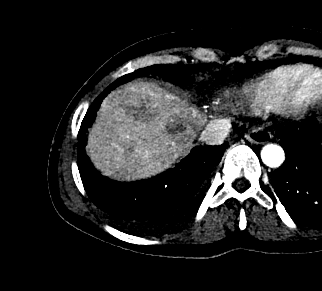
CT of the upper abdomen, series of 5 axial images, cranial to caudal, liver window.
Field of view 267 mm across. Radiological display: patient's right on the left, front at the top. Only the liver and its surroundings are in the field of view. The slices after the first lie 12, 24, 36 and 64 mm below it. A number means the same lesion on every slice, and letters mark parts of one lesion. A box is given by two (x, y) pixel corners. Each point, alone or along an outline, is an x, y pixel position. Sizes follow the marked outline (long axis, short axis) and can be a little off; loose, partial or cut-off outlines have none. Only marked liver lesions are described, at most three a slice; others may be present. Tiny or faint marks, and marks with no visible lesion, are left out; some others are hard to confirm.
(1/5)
Two focal liver lesions are marked on this slice. (1) Hypoattenuating mass, mostly in the right hepatic lobe, at (182, 128). (2) Hypoattenuating focal lesion, in the right lobe, toward the front, at (142, 111). Lesion 1 is hypoattenuating to the liver parenchyma by about 20 HU (85 versus 105 HU).
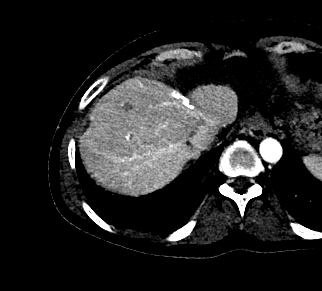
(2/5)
(2) This slice shows a hypoattenuating focal lesion in the right liver lobe, toward the front. This slice passes near its lower end. Location on the image: (126, 106).
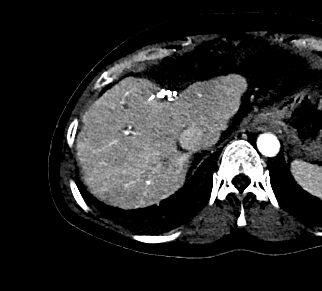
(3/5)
(3) Hypoattenuating lesion in the right liver lobe. This slice passes near its upper end. It lies at (165, 161).
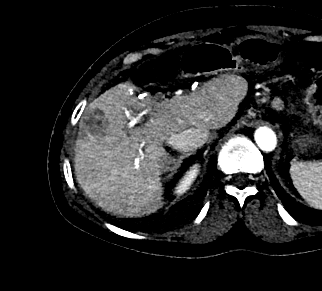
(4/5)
(4) A round hypoattenuating focal lesion is seen in the right hepatic lobe; it measures about 23 x 20 mm on this slice. It measures about 80 HU against about 105 HU in the liver around it. Location on the image: (83, 109)-(107, 134).
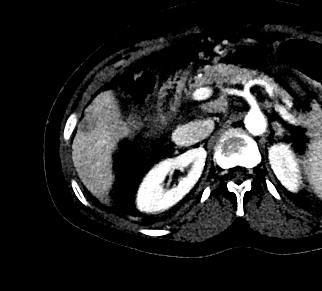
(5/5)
(4) A round hypoattenuating lesion is seen in the right hepatic lobe. This slice passes near its lower end. Its attenuation is about 85 HU; the adjacent liver is about 110 HU. It lies at (87, 125).
Impression: These slices show four marked liver lesions in the right lobe.